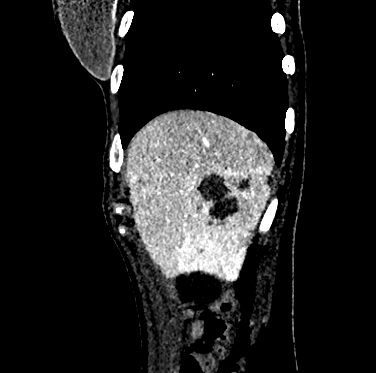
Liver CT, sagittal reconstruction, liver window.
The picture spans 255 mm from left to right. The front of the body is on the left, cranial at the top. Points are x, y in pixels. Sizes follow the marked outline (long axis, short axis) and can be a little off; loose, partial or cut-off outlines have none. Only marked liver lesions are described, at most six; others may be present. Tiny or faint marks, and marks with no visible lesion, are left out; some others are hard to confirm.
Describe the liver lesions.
Two marked liver lesions are seen on this plane. (1) Lobulated hypoattenuating mass lesion, in the right lobe, at (213, 188). (2) 1.0 x 0.8 cm hypoattenuating lesion in the right hepatic lobe, toward the back, at (243, 184).
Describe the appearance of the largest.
Lesion 1 measures about 60 HU against about 155 HU in the liver around it. It is heterogeneous, ranging from about 40 to 150 HU. Its outline is notched, as when neighboring lesions touch. It is well circumscribed.